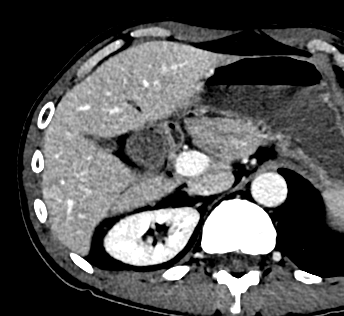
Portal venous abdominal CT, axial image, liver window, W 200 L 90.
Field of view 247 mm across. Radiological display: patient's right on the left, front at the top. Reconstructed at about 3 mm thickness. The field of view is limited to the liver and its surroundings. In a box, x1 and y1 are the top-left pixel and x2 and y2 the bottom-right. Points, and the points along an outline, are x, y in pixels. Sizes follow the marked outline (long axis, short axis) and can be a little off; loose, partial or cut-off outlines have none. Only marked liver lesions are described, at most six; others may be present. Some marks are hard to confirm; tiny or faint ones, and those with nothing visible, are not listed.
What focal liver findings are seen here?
This slice shows a hypoattenuating focal lesion in the right lobe. It is larger on the slices above.
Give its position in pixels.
Position: (56, 182).